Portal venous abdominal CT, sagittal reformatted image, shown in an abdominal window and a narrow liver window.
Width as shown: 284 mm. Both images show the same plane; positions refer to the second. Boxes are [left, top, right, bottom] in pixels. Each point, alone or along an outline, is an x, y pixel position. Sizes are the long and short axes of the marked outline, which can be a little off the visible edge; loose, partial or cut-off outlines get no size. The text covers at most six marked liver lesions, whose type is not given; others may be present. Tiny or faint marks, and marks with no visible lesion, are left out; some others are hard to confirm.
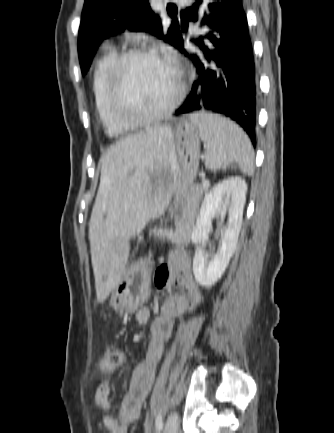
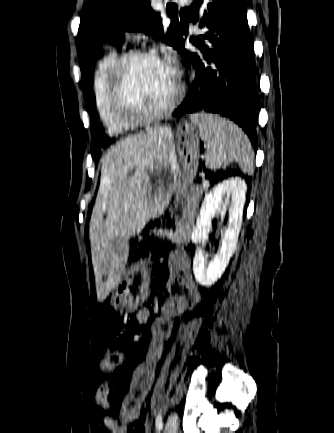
Two marked liver lesions are seen on this plane. (1) Hypoattenuating mass, in the liver, at (157, 182). (2) Hypoattenuating lesion, 8 mm, in the left liver lobe, outline 129,169 135,169 134,175 128,175. Lesion 1 measures about 80 HU against about 105 HU in the liver around it. It shows heterogeneous contrast enhancement, from about 50 to 105 HU.